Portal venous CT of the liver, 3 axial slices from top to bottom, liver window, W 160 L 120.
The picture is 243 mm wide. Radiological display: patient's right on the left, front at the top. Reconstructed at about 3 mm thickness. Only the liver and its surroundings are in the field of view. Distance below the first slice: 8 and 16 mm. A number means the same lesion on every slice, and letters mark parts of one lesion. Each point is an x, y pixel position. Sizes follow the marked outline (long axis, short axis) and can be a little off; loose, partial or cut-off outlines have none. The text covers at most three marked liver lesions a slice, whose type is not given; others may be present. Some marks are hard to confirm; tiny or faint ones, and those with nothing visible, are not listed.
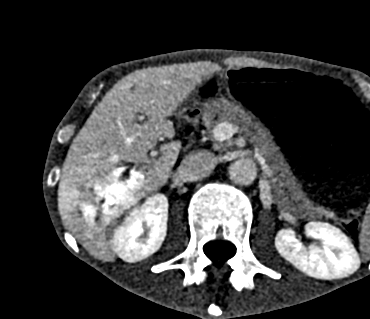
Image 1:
(1) Oval heterogeneous mass lesion in the right lobe, about 48 x 32 mm.
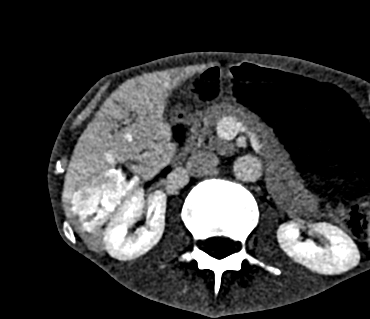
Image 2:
(1) Hyperattenuating mass in the right lobe, about 49 x 28 mm. It measures about 175 HU against about 130 HU in the liver around it. It shows heterogeneous contrast enhancement.
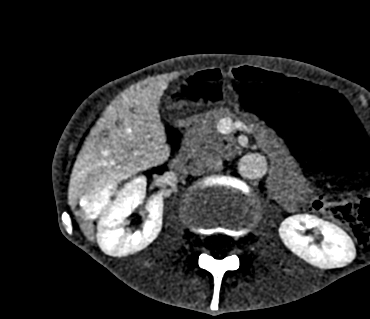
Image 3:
(1) Ovoid hyperattenuating lesion in the right lobe. This slice passes near its lower end. Its attenuation is about 180 HU; the adjacent liver is about 135 HU. Location on the image: (92, 205).
Impression: The scan holds one marked liver lesion in the right lobe.